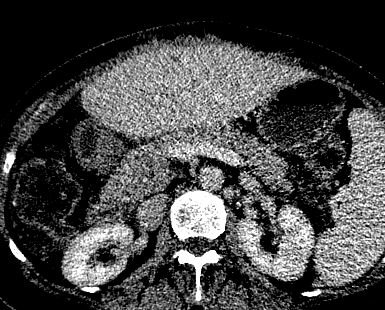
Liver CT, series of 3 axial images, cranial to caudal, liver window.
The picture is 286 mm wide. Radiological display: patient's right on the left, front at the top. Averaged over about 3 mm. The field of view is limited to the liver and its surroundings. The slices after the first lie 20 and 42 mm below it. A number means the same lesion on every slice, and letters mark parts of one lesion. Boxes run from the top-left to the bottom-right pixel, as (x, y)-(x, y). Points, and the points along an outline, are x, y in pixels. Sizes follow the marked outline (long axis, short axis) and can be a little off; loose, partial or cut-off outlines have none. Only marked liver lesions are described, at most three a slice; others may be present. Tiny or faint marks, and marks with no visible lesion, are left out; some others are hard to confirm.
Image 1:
(1) Hypoattenuating focal lesion in the liver, about 0.5 x 0.3 cm. At this size it is too small to characterize. Location on the image: (172, 56)-(177, 60).
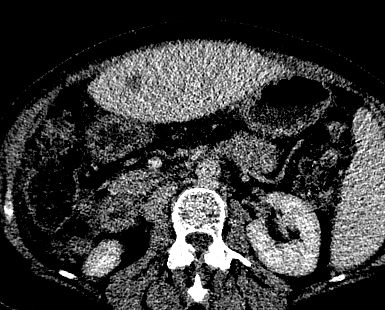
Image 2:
(2) This slice shows a round hypoattenuating focal lesion in the liver, about 1.4 x 1.3 cm. It measures about 55 HU against about 95 HU in the liver around it. Its bounding box is (125, 74)-(141, 91).
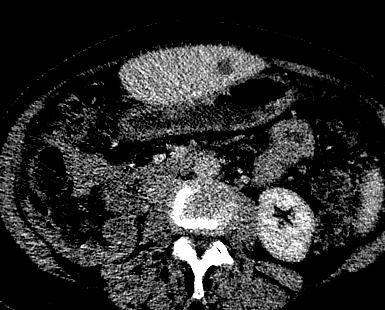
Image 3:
(3) A rounded hypoattenuating focal lesion is seen in the liver; it measures about 1.4 x 1.3 cm on this slice. It measures about 45 HU against about 90 HU in the liver around it. It lies within (215, 58)-(232, 75).
Impression: These slices show three marked liver lesions. The largest spans 13 mm transverse, 13 mm anteroposterior and 13 mm craniocaudal, volume about 1.3 mL.